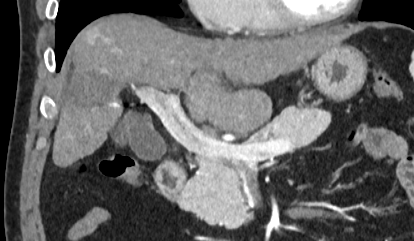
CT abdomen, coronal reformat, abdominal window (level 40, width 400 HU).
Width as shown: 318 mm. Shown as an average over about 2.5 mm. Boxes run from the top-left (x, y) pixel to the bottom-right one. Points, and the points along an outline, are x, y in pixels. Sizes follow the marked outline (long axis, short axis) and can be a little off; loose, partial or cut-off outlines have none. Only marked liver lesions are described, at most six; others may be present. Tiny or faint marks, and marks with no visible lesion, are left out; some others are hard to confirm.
FINDINGS: There is an oval hypoattenuating lesion in the right hepatic lobe, measuring about 40 x 30 mm. Its attenuation is about 35 HU; the adjacent liver is about 60 HU. Its bounding box is (70, 70) to (119, 108).
Impression: Oval hypoattenuating lesion in the right hepatic lobe, 4.0 cm on this plane.